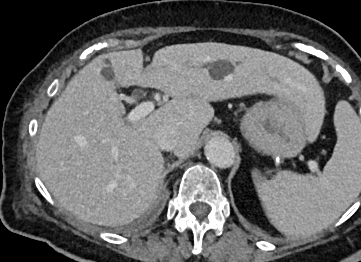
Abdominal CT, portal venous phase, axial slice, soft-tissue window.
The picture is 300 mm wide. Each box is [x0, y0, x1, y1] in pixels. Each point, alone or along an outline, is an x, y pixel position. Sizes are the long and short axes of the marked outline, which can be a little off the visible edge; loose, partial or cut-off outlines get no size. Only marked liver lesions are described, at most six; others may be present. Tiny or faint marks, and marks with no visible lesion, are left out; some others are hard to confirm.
Findings: This slice shows three marked liver lesions. (1) 21 x 16 mm ovoid hypoattenuating lesion in the left lobe, within [209, 60, 233, 79]. (2) Round hypoattenuating lesion, 12 x 10 mm, in the liver, within [101, 66, 114, 80]. (3) Hypoattenuating lesion, 5 mm, in the liver, within [104, 59, 109, 64]. At this size, lesion 3 is too small to characterize. Lesion 1 is hypoattenuating to the liver parenchyma by about 85 HU (10 versus 95 HU). It is well defined.
Summary: Three liver lesions, the largest 2.1 cm on this slice. All are hypoattenuating to the liver.